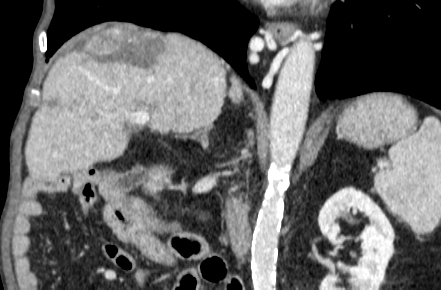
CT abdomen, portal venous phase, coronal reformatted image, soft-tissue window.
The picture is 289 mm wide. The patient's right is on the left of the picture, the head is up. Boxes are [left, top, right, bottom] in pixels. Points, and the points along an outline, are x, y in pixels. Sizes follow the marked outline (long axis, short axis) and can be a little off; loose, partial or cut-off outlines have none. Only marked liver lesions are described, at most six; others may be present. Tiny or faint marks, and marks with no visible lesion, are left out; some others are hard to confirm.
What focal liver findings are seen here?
A hypoattenuating lesion is seen in the right liver lobe.
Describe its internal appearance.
It is hypoattenuating to the liver parenchyma by about 65 HU (55 versus 120 HU). It enhances only in part, measuring from about 30 to 100 HU.
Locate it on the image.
It lies at (122, 48).